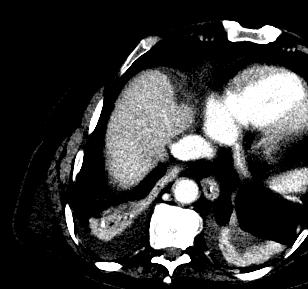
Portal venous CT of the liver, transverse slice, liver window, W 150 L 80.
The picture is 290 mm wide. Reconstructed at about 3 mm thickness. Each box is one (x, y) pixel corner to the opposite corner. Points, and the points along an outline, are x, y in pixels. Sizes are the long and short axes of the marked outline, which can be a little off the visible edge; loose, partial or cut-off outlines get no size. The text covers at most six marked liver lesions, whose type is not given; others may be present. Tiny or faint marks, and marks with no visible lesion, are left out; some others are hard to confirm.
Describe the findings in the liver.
No focal liver lesion is marked on this slice. The liver measures about 105 HU.